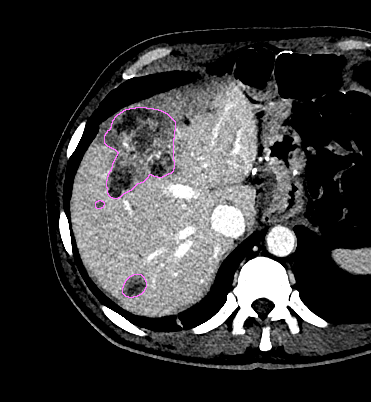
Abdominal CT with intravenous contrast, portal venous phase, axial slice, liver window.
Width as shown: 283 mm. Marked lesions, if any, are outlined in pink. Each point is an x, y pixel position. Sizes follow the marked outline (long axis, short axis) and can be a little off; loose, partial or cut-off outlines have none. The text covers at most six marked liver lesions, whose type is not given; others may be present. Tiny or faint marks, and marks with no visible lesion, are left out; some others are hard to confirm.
Three marked liver lesions are seen on this slice. (1) Hypoattenuating mass, 76 x 57 mm, mainly in the right lobe, at (143, 137). (2) 19 x 15 mm hypoattenuating lesion in the right hepatic lobe, toward the back, at (135, 285). (3) Hypoattenuating lesion, 6 mm, in the right liver lobe, at (99, 204). At this size, lesion 3 is too small to characterize. Lesion 1's attenuation is about 75 HU; the adjacent liver is about 120 HU. It enhances unevenly, from about 40 to 115 HU.